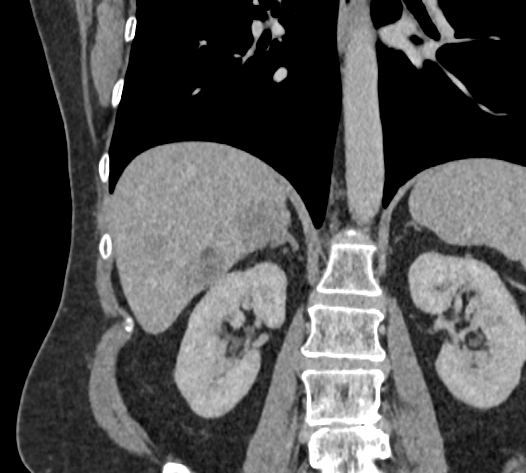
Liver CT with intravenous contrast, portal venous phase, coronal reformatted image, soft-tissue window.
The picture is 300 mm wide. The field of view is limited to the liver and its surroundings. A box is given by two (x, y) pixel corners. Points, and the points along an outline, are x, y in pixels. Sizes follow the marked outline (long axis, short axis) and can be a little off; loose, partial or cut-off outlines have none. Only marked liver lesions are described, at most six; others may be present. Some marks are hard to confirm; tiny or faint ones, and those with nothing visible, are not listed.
{"findings": "At least three marked liver lesions are seen on this plane. (1) 31 by 28 mm rounded hypoattenuating mass in the right hepatic lobe, abutting the liver capsule, outline (254, 198) (266, 198) (267, 200) (273, 200) (279, 203) (284, 210) (284, 222) (281, 232) (276, 239) (250, 248) (243, 244) (233, 219) (236, 210). (2) Ovoid hypoattenuating mass lesion, 30 by 17 mm, in the right hepatic lobe, outline (209, 245) (221, 252) (224, 258) (224, 266) (220, 273) (214, 280) (208, 281) (201, 287) (181, 287) (178, 281) (178, 274) (181, 268) (188, 261) (197, 258) (202, 249). (3) Round hypoattenuating lesion, 10 by 8 mm, in the right liver lobe, outline (151, 235) (156, 235) (162, 240) (162, 244) (158, 250) (152, 250) (146, 243) (146, 238).", "appearance": "Lesion 1 measures about 55 HU against about 80 HU in the liver around it.", "impression": "Multiple liver lesions in the right lobe, up to 3.1 cm here. All are hypoattenuating to the liver."}